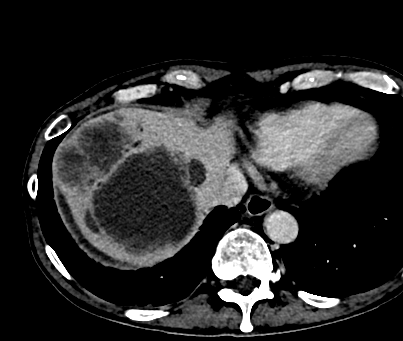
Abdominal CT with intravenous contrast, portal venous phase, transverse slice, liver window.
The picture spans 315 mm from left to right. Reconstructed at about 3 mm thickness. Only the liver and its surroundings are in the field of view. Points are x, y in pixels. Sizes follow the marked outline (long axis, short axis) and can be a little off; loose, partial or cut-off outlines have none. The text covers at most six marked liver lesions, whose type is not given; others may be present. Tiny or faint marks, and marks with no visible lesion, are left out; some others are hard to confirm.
Description: A hypoattenuating lesion is seen mainly in the right lobe; it measures about 121 x 87 mm overall on this slice. Its attenuation is about 30 HU; the adjacent liver is about 85 HU. It may consist of adjoining lesions.
Summary: Hypoattenuating lesion, 12.1 cm, mainly in the right lobe.